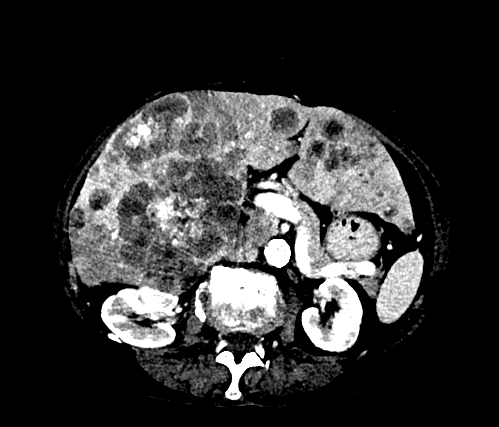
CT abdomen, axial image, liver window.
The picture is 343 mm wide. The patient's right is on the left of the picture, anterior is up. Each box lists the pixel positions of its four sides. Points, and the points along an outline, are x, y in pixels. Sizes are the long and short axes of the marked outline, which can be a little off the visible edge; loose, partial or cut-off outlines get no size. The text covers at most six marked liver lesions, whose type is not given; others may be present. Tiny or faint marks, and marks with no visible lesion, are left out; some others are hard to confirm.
- Findings: This slice shows at least six marked areas, which belong to at least two liver lesions. (1a) Lobulated hypoattenuating part in the liver, 13.9 x 9.3 cm overall, within left=109, top=95, right=242, bottom=293. (1b) Hypoattenuating part in the left hepatic lobe, at (334, 156). (1c) 2.0 x 1.8 cm hypoattenuating part in the left liver lobe, outline (284, 107) (290, 107) (294, 110) (298, 120) (297, 125) (290, 130) (274, 130) (271, 126) (272, 113) (275, 110). (1d) Hypoattenuating part, 1.6 x 1.3 cm, in the right liver lobe, outline (97, 190) (105, 191) (108, 194) (110, 200) (103, 208) (92, 209) (89, 204) (90, 197). (2) Oval hypoattenuating lesion, 1.3 x 1.0 cm, in the right hepatic lobe, outline (76, 210) (80, 210) (84, 216) (84, 224) (78, 228) (72, 226) (71, 224) (71, 215). (1e) 1.0 x 1.0 cm hypoattenuating part in the left lobe, outline (385, 205) (393, 206) (395, 208) (396, 213) (392, 218) (386, 218) (383, 215) (382, 212).
- Appearance: Part 1a's attenuation is about 95 HU; the adjacent liver is about 130 HU. It is heterogeneous, ranging from about 55 to 155 HU. It could be a cluster of lesions or two adjacent lesions that have merged.
- Impression: Multiple liver lesions in both lobes, up to 13.9 cm here. All are hypoattenuating to the liver.